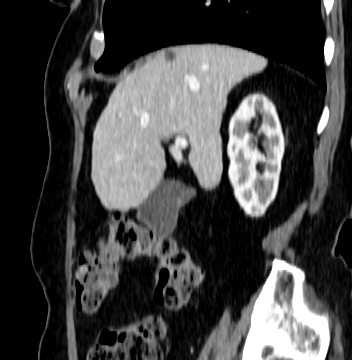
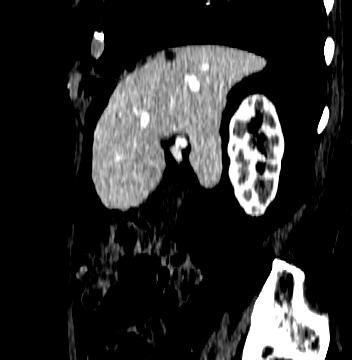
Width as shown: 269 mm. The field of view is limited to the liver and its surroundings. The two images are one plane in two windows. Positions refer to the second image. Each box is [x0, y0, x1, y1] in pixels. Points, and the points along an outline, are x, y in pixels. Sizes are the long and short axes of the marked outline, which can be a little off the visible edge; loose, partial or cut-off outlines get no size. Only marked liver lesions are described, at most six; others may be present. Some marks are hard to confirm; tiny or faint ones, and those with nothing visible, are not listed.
Portal venous abdominal CT, sagittal reformat, shown in an abdominal window and a narrow liver window.
- Findings: A hypoattenuating focal lesion is seen in the right hepatic lobe, subcapsular; it measures about 10 by 8 mm on this plane.
- Appearance: Its attenuation is about 20 HU; the adjacent liver is about 125 HU. Its margin is well defined.
- Position: [165, 50, 174, 62].
- Impression: Hypoattenuating focal lesion in the right hepatic lobe, up to 1.0 cm here.